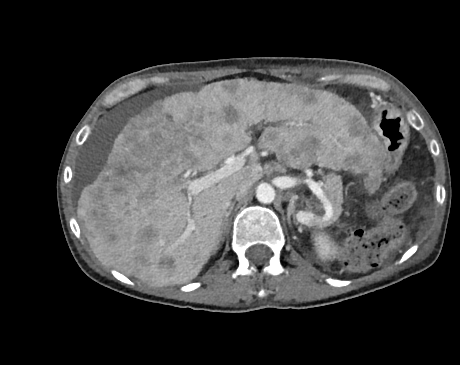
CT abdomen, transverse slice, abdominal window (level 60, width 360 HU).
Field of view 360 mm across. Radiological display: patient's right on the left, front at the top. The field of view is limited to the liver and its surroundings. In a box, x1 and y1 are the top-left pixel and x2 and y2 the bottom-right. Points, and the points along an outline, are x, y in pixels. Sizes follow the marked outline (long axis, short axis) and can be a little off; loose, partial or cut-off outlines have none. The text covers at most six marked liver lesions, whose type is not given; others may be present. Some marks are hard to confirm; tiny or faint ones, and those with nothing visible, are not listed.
Findings: This slice shows at least 11 marked areas, which belong to at least six liver lesions. (1a) Large lobulated hypoattenuating part, mainly in the right lobe, at (156, 149). (2a) Hypoattenuating part, in the left hepatic lobe, at (367, 157). (2b) Ovoid hypoattenuating part, 2.8 x 2.2 cm, mainly in the left lobe, within x1=288 y1=133 x2=320 y2=163. (1b) 1.8 x 1.6 cm round hypoattenuating part in the right liver lobe, toward the back, within x1=137 y1=223 x2=157 y2=244. (1c) Hypoattenuating part, 1.6 x 1.4 cm, in the liver, within x1=221 y1=105 x2=239 y2=123. (1d) Hypoattenuating part, in the right hepatic lobe, posteriorly, at (140, 258). Part 1a's attenuation is about 80 HU; the adjacent liver is about 105 HU. It may consist of adjoining lesions.
Summary: Multiple liver lesions in both lobes. All are hypoattenuating to the liver.